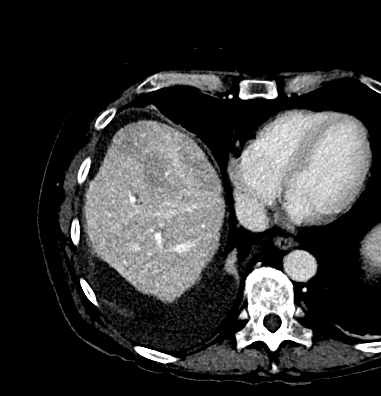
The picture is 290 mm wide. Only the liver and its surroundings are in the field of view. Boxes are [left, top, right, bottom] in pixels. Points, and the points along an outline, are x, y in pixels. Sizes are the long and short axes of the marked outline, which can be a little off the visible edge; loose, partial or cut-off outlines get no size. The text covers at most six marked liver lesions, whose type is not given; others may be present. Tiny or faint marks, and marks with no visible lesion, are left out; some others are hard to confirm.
Liver CT with intravenous contrast, portal venous phase, axial slice, liver window.
Findings: This slice shows a large lobulated lesion with heterogeneous contrast enhancement mainly in the right lobe. It could be a cluster of lesions or two adjacent lesions that have merged. Location on the image: (160, 164).
IMPRESSION: Large lobulated lesion with heterogeneous contrast enhancement mainly in the right lobe.